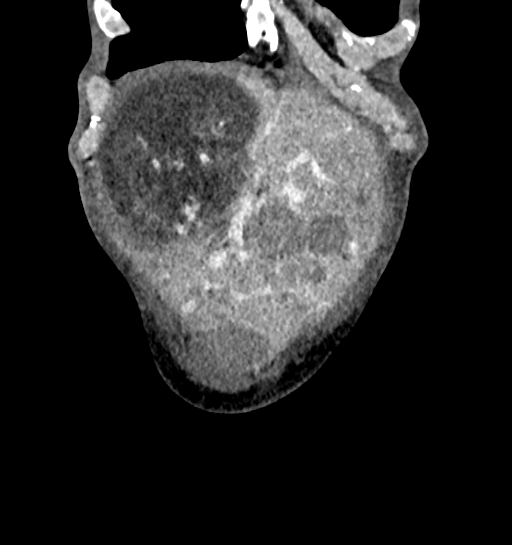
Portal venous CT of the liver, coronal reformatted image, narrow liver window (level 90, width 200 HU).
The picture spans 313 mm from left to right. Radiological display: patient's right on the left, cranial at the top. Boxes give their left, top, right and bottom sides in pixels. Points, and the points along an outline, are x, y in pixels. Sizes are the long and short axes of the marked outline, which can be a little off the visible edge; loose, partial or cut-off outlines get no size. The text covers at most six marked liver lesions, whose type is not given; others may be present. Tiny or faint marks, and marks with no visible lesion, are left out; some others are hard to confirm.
Description: There are at least four marked areas on this plane; they are parts of at least two liver lesions. (1a) Large hypoattenuating part in the liver, at (176, 160). (1b) Lobulated hypoattenuating part in the left liver lobe, 64 x 36 mm overall, outline (272, 201) (285, 203) (294, 217) (302, 224) (307, 224) (320, 214) (337, 214) (346, 222) (351, 235) (338, 238) (337, 243) (333, 244) (330, 254) (325, 256) (316, 256) (309, 249) (301, 248) (296, 256) (263, 259) (250, 246) (247, 227) (253, 214). (2) Lesion, in the left hepatic lobe, at (229, 336). Only its margin lies in this plane. (1c) Hypoattenuating part in the left liver lobe, at (314, 272). Part 1a's attenuation is about 50 HU; the adjacent liver is about 110 HU. It is partially enhancing, ranging from about 30 to 85 HU.
Conclusion: Multiple liver lesions.